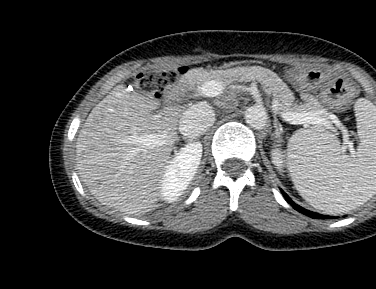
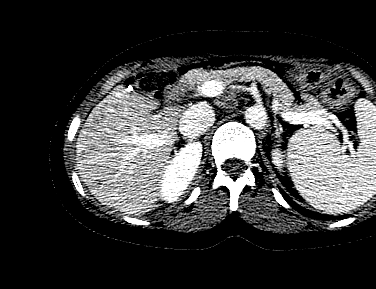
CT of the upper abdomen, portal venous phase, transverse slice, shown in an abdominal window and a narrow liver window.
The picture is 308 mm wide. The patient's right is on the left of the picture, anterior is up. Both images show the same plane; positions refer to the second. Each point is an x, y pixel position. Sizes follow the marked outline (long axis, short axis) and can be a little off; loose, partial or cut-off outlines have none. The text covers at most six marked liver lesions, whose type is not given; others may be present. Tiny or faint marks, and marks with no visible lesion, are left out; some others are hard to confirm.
Hypoattenuating lesion in the right liver lobe, posteriorly, about 3 mm. At this size it is too small to characterize. Position: (99, 182).